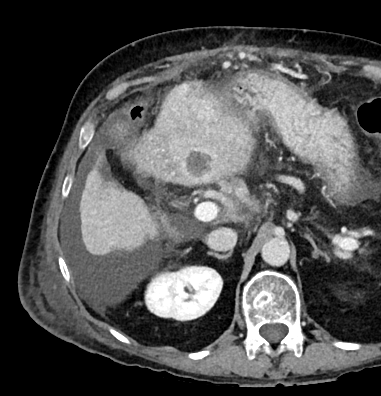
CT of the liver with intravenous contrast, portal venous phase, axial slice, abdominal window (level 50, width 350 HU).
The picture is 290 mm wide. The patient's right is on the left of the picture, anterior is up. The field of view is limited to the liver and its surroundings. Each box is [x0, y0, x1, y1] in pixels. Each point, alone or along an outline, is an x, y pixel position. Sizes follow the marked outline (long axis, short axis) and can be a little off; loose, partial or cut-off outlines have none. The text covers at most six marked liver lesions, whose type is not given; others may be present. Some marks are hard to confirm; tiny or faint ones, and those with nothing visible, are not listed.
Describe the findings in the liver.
A hypoattenuating, poorly enhancing focal lesion is seen in the liver; it measures about 20 x 20 mm on this slice.
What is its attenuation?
Its attenuation is about 50 HU; the adjacent liver is about 125 HU.
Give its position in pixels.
Its outline runs through 191,152 204,153 210,157 208,171 200,176 195,176 191,174 187,169 186,159.